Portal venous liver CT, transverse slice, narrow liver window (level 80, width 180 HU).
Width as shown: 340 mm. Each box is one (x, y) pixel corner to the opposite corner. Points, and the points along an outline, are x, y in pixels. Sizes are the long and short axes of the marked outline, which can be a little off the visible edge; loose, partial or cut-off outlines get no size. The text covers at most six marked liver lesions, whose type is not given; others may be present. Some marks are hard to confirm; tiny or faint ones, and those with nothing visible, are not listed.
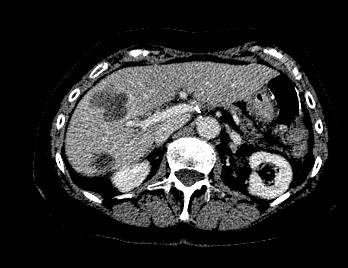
Two marked liver lesions are seen on this slice. (1) Hypoattenuating, poorly enhancing lesion, 3.9 x 3.2 cm, in the right hepatic lobe, anteriorly, within (89, 85) to (127, 121). (2) 2.3 x 1.8 cm poorly enhancing, hypoattenuating focal lesion in the right liver lobe, within (90, 152) to (113, 170). Lesion 1's attenuation is about 50 HU; the adjacent liver is about 95 HU.